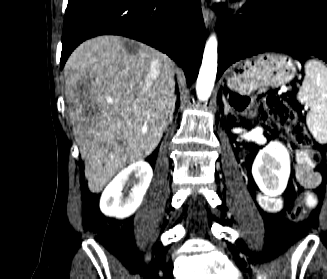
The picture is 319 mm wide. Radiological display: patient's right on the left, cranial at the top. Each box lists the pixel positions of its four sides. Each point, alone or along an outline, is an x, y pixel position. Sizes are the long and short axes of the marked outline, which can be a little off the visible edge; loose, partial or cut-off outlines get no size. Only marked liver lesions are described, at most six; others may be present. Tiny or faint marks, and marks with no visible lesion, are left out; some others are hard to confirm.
CT of the upper abdomen, coronal reformatted image, narrow liver window (level 90, width 200 HU).
- Findings: There are three marked areas on this plane; they are parts of two liver lesions. (1a) Large hypoattenuating part, in the right liver lobe, at (88, 111). (1b) 1.9 x 1.4 cm oval hypoattenuating part in the right hepatic lobe, subcapsular, outline (125, 39) (130, 39) (131, 41) (136, 41) (137, 43) (139, 43) (140, 48) (135, 54) (128, 54) (127, 52) (125, 52) (123, 50) (122, 41) (124, 41). (2) Hypoattenuating lesion, in the right lobe, at (121, 141).
- Appearance: Part 1a is hypoattenuating to the liver parenchyma by about 25 HU (80 versus 105 HU). It may consist of adjoining lesions.
- Impression: Multiple liver lesions in the right lobe. All are hypoattenuating to the liver.